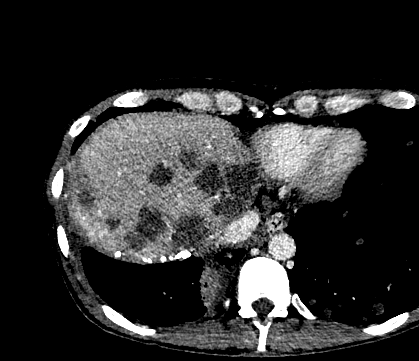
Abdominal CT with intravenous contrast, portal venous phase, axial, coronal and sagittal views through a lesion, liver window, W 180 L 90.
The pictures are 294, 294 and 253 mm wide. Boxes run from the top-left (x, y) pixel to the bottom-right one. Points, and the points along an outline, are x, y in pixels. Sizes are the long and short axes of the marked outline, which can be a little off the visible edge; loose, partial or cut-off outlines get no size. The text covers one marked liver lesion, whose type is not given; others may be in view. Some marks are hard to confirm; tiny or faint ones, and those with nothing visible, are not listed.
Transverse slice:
Ovoid hypoattenuating, poorly enhancing lesion mostly in the right hepatic lobe, about 31 by 23 mm. It is hypoattenuating to the liver parenchyma by about 55 HU (40 versus 95 HU). Position: (171, 214) to (211, 249).
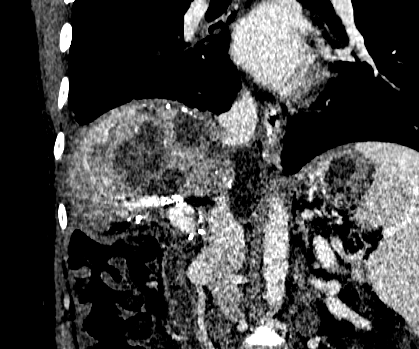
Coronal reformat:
30 by 27 mm. Its bounding box is (171, 111) to (212, 149).
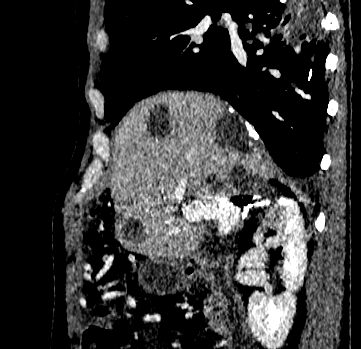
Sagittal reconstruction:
33 by 25 mm. Location on the image: (214, 111) to (250, 153).
Conclusion: The lesion has a longest axial diameter of 31 mm over all slices, spans 31 mm from top to bottom and holds about 11 mL.